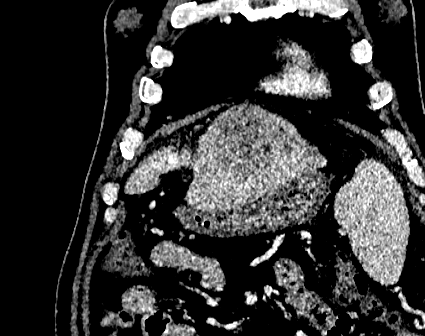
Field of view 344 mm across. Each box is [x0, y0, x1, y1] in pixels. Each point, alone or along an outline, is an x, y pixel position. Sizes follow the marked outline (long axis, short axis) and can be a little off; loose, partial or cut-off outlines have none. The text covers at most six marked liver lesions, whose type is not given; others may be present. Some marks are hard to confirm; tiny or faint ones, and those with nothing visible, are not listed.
Abdominal CT, portal venous phase, coronal reformatted image, narrow liver window (level 80, width 160 HU).
{"findings": "Round hypoattenuating mass in the left hepatic lobe, about 71 x 62 mm.", "appearance": "Its attenuation is about 80 HU; the adjacent liver is about 105 HU.", "position": "[208, 106, 295, 181].", "impression": "Round hypoattenuating mass in the left hepatic lobe, 7.1 cm on this plane."}